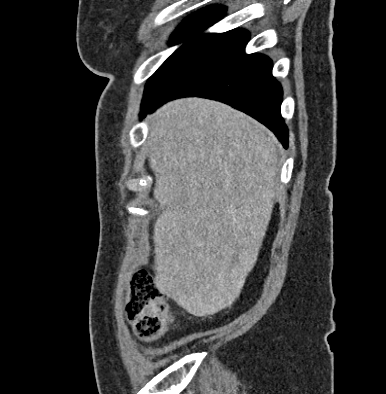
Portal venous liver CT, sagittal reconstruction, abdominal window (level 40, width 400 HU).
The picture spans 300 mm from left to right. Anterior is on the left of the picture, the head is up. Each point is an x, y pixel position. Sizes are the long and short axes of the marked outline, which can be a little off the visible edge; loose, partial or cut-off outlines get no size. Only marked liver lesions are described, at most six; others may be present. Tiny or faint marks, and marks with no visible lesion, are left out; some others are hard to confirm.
This plane shows an ovoid poorly enhancing, hypoattenuating lesion in the right liver lobe, about 10 by 8 mm. It measures about 45 HU against about 80 HU in the liver around it. Position: (234, 261).